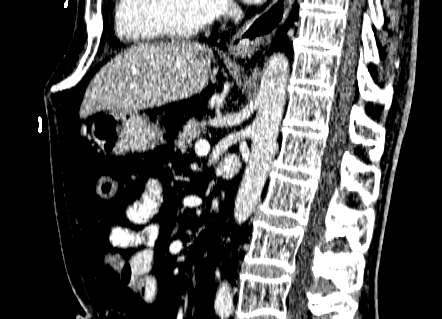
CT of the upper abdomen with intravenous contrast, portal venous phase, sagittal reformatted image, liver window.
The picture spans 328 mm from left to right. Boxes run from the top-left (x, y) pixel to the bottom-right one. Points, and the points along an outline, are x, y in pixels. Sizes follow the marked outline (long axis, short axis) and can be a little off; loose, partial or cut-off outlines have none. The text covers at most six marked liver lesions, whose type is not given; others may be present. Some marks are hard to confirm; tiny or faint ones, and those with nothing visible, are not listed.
Hypoattenuating lesion in the left liver lobe, about 8 x 5 mm. It is too small to characterize. Its bounding box is (197, 51) to (207, 58).